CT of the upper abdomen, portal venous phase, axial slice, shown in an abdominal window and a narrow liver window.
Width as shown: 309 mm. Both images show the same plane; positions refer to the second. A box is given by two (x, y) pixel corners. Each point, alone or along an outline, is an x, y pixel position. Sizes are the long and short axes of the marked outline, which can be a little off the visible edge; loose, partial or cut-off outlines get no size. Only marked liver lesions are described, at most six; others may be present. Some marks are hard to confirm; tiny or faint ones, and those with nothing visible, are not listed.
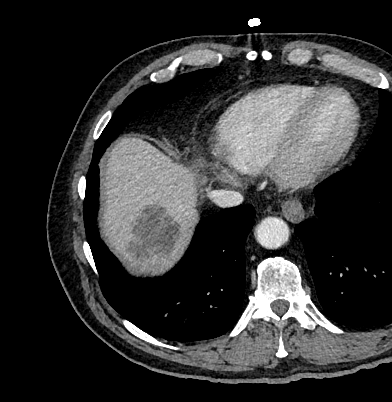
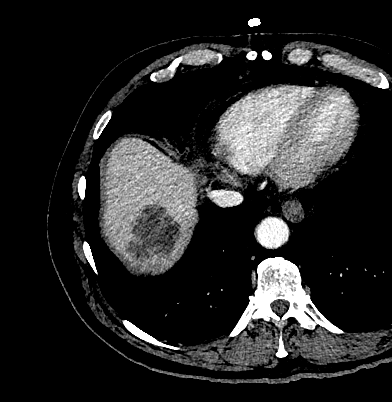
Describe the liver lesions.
Round hypoattenuating mass in the right lobe, about 4.6 x 3.9 cm.
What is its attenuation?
It is hypoattenuating to the liver parenchyma by about 60 HU (40 versus 100 HU). It is well defined.
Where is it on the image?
Its edge follows (151, 205) (158, 205) (163, 207) (166, 212) (178, 223) (180, 234) (173, 250) (170, 253) (154, 255) (146, 259) (138, 259) (133, 257) (127, 250) (127, 245) (132, 235) (131, 226) (132, 222) (140, 212) (145, 207).